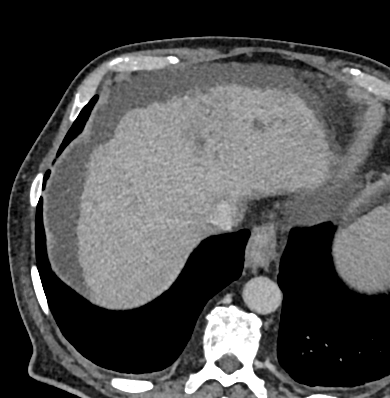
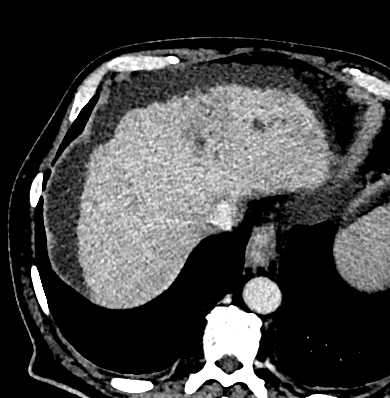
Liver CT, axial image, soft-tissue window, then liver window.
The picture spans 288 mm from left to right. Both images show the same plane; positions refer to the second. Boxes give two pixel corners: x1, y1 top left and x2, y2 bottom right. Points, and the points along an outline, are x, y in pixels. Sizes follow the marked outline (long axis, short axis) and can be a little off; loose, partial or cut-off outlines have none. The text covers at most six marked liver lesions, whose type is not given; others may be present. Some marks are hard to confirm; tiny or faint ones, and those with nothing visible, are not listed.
This slice shows two marked liver lesions. (1) Faintly hypoattenuating lesion in the left lobe, at (202, 134). It is larger on the slices below. (2) Hypoattenuating lesion, 10 x 8 mm, in the left lobe, outline 255,119 263,122 264,128 262,130 257,130 253,128 252,122. Lesion 1's attenuation is about 70 HU; the adjacent liver is about 85 HU. It may consist of adjoining lesions.